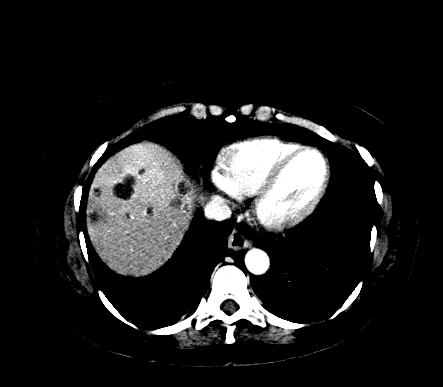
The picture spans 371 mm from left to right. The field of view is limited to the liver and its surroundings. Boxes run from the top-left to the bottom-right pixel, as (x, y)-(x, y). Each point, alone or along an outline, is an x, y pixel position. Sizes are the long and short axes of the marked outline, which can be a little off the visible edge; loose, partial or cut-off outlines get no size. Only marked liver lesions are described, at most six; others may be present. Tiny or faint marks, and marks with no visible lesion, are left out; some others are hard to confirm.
Liver CT, transverse slice, liver window, W 150 L 80.
Findings: Seven marked liver lesions are seen on this slice. (1) Hypoattenuating lesion, 22 x 16 mm, in the right liver lobe, outline (126, 176) (132, 176) (134, 178) (134, 183) (133, 191) (131, 195) (125, 199) (116, 196) (113, 192) (113, 187) (117, 183) (121, 182). (2) Hypoattenuating lesion, in the right liver lobe, at (97, 215). (3) 11 x 10 mm hypoattenuating lesion in the liver, outline (181, 182) (186, 183) (189, 187) (188, 191) (184, 194) (180, 193) (178, 190) (178, 185). (4) Hypoattenuating lesion, 8 mm, in the liver, outline (175, 199) (178, 199) (180, 201) (180, 204) (177, 207) (171, 204) (172, 201). (5) 6 mm hypoattenuating focal lesion in the right lobe, within (94, 189)-(100, 194). (6) 6 mm hypoattenuating lesion in the right hepatic lobe, within (147, 208)-(152, 213). At this size, lesions 5 and 6 are too small to characterize. Lesion 1 measures about 5 HU against about 105 HU in the liver around it. It is well defined.
Conclusion: Multiple liver lesions. All are hypoattenuating to the liver.